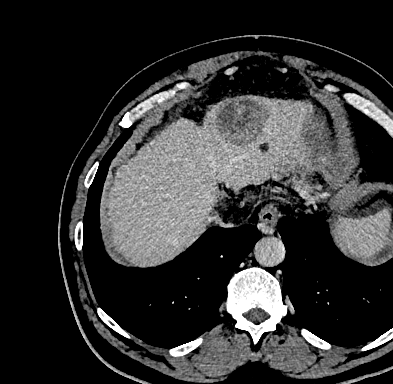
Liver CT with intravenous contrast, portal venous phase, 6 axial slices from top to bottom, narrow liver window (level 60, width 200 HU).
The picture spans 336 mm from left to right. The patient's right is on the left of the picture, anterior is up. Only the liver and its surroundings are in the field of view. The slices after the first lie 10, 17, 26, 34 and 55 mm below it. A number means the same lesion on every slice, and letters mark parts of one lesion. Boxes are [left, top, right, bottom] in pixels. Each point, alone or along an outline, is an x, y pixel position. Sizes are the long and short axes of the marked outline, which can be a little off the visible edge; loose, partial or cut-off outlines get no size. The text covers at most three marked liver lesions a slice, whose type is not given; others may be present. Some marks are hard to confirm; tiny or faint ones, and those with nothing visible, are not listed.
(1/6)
Two focal liver lesions are marked on this slice. (1) 4.7 x 4.0 cm rounded poorly enhancing, hypoattenuating lesion in the left lobe, within [215, 98, 268, 144]. (2) 0.8 cm hypoattenuating lesion in the left lobe, within [260, 143, 267, 151]. Lesion 2 is too small to characterize. Lesion 1 is hypoattenuating to the liver parenchyma by about 40 HU (45 versus 85 HU).
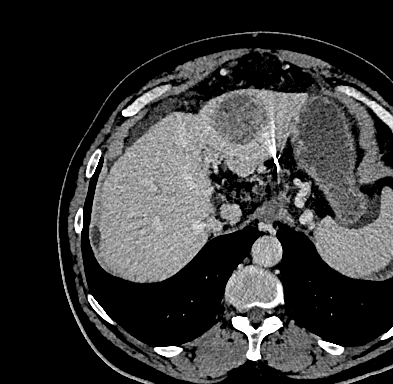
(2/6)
(1) There is a rounded poorly enhancing, hypoattenuating mass lesion in the left lobe, measuring about 5.0 x 4.4 cm. It is hypoattenuating to the liver parenchyma by about 40 HU (45 versus 85 HU). It lies within [211, 93, 267, 144].
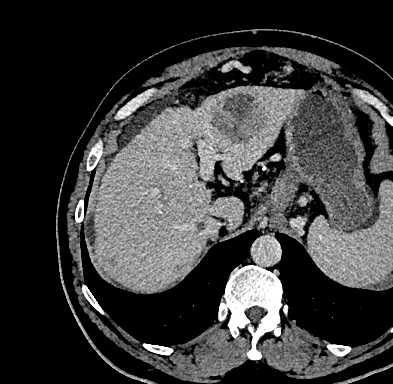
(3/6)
Two marked liver lesions are seen on this slice. (1) Rounded poorly enhancing, hypoattenuating mass lesion, 4.7 x 4.2 cm, in the left liver lobe, within [211, 93, 265, 142]. (3) Hypoattenuating lesion, 0.4 cm, in the right lobe, within [177, 266, 180, 269]. Lesion 3 is too small to characterize. Lesion 1's attenuation is about 50 HU; the adjacent liver is about 85 HU.
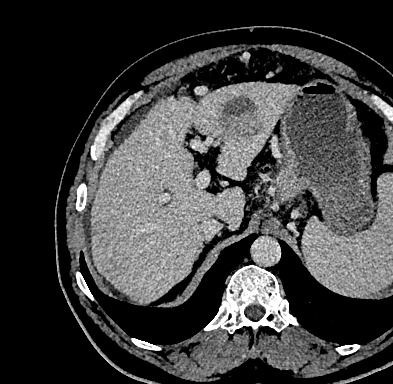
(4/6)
(1) There is a round hypoattenuating mass in the left hepatic lobe, measuring about 3.9 x 3.6 cm. It is hypoattenuating to the liver parenchyma by about 25 HU (55 versus 80 HU). Its bounding box is [219, 96, 262, 136].
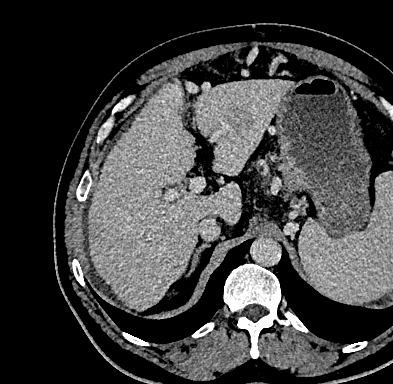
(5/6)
(1) This slice shows a slightly hypoattenuating lesion in the left hepatic lobe. It is larger on the slices above. Its attenuation is about 65 HU; the adjacent liver is about 80 HU. Location on the image: (241, 123).
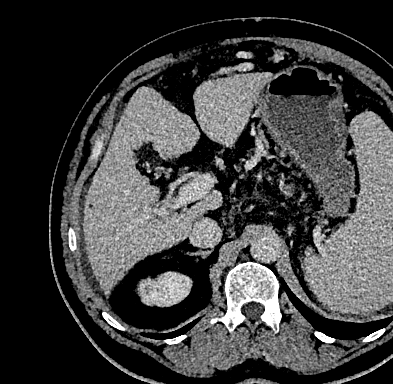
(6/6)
(4) There is a hypoattenuating focal lesion in the right lobe, measuring about 0.4 cm. It is too small to characterize. Location on the image: [88, 203, 92, 207].
Impression: These slices show four marked liver lesions in both lobes.